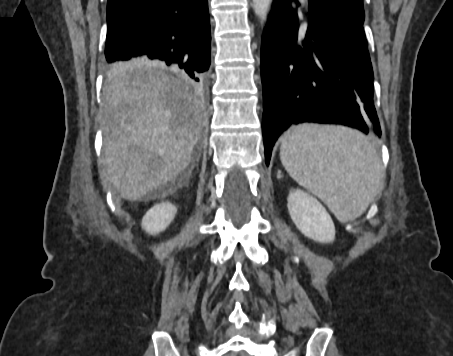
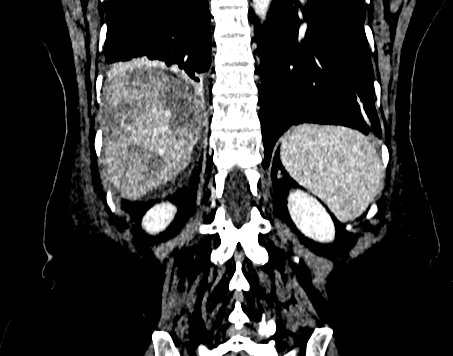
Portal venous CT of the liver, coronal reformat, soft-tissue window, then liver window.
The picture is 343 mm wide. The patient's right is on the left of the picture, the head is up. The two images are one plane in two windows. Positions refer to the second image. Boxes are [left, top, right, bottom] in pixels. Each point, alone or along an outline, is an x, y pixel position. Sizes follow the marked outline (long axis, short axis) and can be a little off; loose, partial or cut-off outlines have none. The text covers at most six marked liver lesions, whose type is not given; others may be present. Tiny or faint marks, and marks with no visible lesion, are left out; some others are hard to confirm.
- Findings: Two marked liver lesions are seen on this plane. (1) Large hypoattenuating mass, mostly in the right hepatic lobe, at (147, 85). This plane passes near its edge. (2) Lobulated hypoattenuating lesion in the right lobe, at (152, 162).
- Appearance: Lesion 1's attenuation is about 55 HU; the adjacent liver is about 80 HU. It could be a cluster of lesions or two adjacent lesions that have merged.
- Impression: Two liver lesions in the right lobe on this plane.